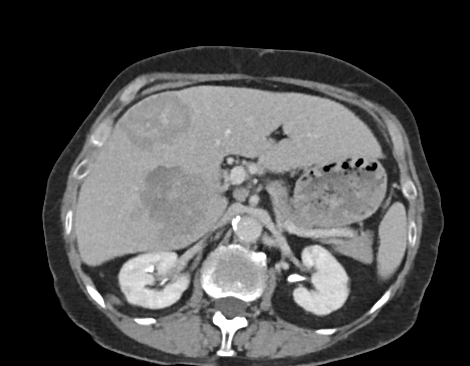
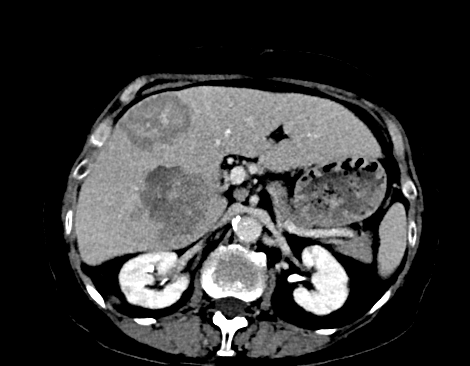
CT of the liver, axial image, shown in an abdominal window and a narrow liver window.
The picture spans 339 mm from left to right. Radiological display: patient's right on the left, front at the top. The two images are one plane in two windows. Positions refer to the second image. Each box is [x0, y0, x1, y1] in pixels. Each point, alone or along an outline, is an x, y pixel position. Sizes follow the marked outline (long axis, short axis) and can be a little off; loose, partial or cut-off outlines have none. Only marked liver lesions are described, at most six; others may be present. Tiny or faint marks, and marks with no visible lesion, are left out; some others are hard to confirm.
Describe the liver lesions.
One marked liver lesion appears as two separate parts on this slice. (1a) Hypoattenuating part, 64 by 55 mm, in the liver, within [133, 166, 216, 240]. (1b) Slightly hypoattenuating part, 52 by 34 mm, in the liver, within [120, 94, 189, 150].
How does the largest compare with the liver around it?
Part 1a measures about 70 HU against about 100 HU in the liver around it.